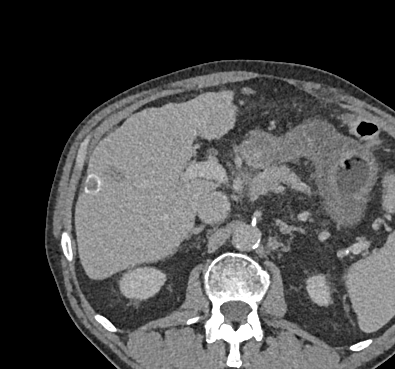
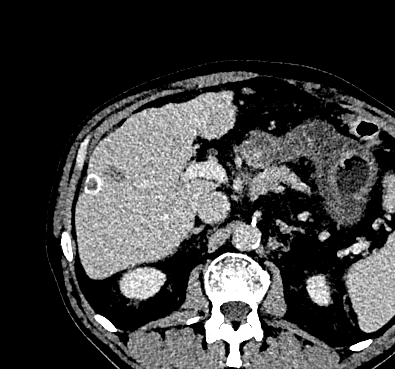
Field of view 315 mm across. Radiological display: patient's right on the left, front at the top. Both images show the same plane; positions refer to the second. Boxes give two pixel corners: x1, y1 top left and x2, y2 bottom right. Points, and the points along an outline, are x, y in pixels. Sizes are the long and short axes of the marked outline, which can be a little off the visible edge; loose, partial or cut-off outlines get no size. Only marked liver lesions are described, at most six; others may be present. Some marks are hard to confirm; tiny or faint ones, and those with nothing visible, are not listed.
Abdominal CT, axial slice, shown in an abdominal window and a narrow liver window.
On this image: Two marked liver lesions are seen on this slice. (1) Ovoid hypoattenuating lesion, 18 x 13 mm, in the right lobe, within x1=103 y1=166 x2=124 y2=182. (2) Hypoattenuating lesion, in the right lobe, at (92, 184). Lesion 1's attenuation is about 50 HU; the adjacent liver is about 75 HU.
Summary: Multiple liver lesions in the right lobe.